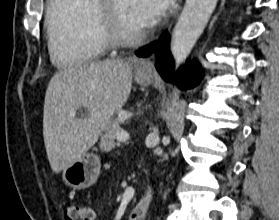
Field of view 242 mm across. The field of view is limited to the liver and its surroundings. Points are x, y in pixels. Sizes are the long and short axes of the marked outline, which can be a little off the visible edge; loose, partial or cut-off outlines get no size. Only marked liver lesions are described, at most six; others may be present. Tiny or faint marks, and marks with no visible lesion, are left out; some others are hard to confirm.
CT of the upper abdomen, sagittal reconstruction, soft-tissue window.
{"findings": "There is a hypoattenuating focal lesion in the left liver lobe, measuring about 14 by 12 mm.", "appearance": "It is hypoattenuating to the liver parenchyma by about 75 HU (10 versus 85 HU). It is well defined.", "position": "(81, 113).", "impression": "Hypoattenuating focal lesion in the left liver lobe, up to 1.4 cm here."}